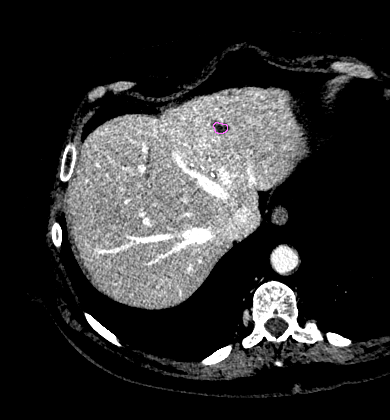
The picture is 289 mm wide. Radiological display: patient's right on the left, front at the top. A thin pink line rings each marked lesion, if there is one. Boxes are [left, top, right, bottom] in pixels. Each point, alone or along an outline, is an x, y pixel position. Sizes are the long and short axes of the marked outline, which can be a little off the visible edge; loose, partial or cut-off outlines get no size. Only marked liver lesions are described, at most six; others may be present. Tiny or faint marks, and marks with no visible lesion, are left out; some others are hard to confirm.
Abdominal CT, portal venous phase, transverse slice, liver window.
- Findings: A hypoattenuating lesion is seen in the liver; it measures about 10 x 7 mm on this slice.
- Appearance: It measures about 25 HU against about 120 HU in the liver around it. It is well circumscribed.
- Impression: Hypoattenuating lesion in the liver, 1.0 cm on this slice.